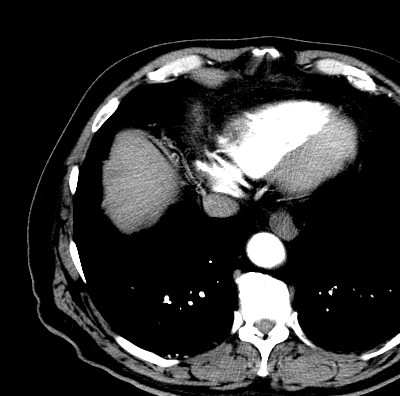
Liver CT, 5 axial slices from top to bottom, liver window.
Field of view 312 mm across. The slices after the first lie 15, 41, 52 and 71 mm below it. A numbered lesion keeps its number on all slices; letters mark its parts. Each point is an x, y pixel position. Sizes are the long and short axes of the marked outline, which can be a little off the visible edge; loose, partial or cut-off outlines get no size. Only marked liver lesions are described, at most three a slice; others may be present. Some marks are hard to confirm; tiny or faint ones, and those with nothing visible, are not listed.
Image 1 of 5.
(1) There is a hypoattenuating lesion in the right lobe. It is larger on the slices below. It measures about 15 HU against about 45 HU in the liver around it. It lies at (147, 220).
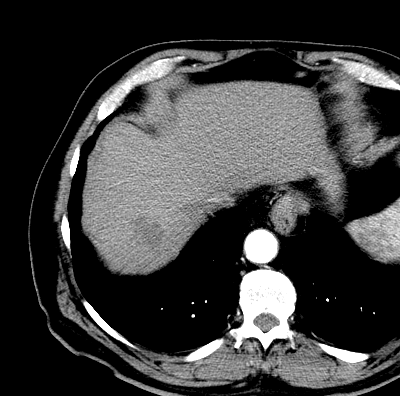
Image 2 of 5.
(1) A slightly hypoattenuating focal lesion is seen in the right lobe. Its attenuation is about 45 HU; the adjacent liver is about 60 HU. Location on the image: (145, 226).
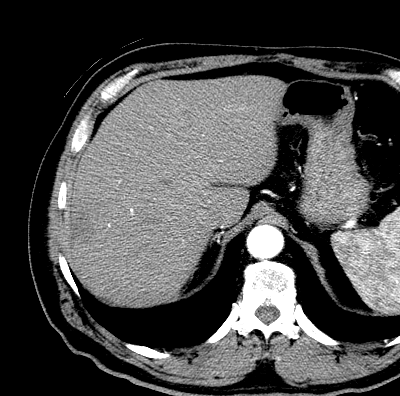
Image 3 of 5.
(2) This slice shows a faintly hypoattenuating focal lesion in the right lobe. It is larger on the slices below. Its attenuation is about 45 HU; the adjacent liver is about 55 HU. It lies at (82, 226).
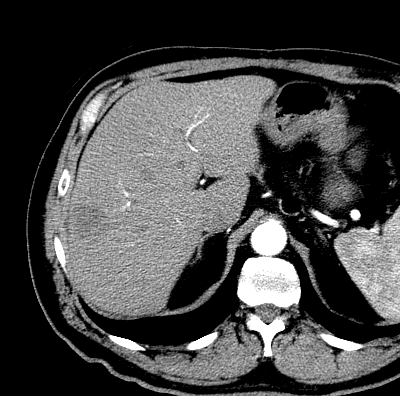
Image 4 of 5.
(2) There is a rounded faintly hypoattenuating lesion in the right lobe, measuring about 31 by 28 mm. It is hypoattenuating to the liver parenchyma by about 15 HU (45 versus 60 HU).
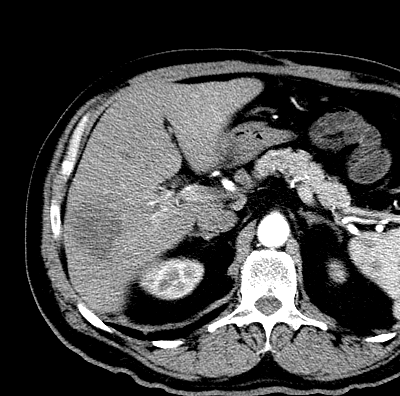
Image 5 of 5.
(2) This slice shows a rounded hypoattenuating lesion in the right liver lobe, about 49 by 43 mm. It is hypoattenuating to the liver parenchyma by about 20 HU (40 versus 60 HU).
Summary: Two marked liver lesions are seen on these slices in the right lobe. The largest is 4.3 x 5.1 x 5.2 cm in extent (transverse x anteroposterior x craniocaudal), about 44 mL.